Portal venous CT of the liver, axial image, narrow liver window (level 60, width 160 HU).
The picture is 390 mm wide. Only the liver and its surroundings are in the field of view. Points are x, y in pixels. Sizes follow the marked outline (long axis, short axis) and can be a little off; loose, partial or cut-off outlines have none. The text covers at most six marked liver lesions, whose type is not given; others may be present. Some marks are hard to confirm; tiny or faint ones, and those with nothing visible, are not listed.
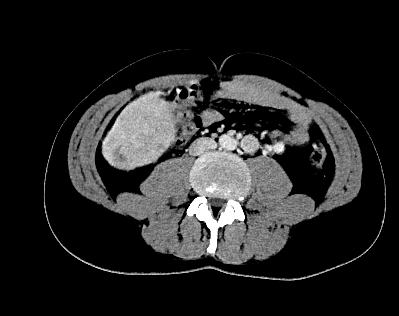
Description: Lesion in the right lobe. It is larger on the slices above. It lies at (122, 156).
Impression: Lesion in the right lobe.